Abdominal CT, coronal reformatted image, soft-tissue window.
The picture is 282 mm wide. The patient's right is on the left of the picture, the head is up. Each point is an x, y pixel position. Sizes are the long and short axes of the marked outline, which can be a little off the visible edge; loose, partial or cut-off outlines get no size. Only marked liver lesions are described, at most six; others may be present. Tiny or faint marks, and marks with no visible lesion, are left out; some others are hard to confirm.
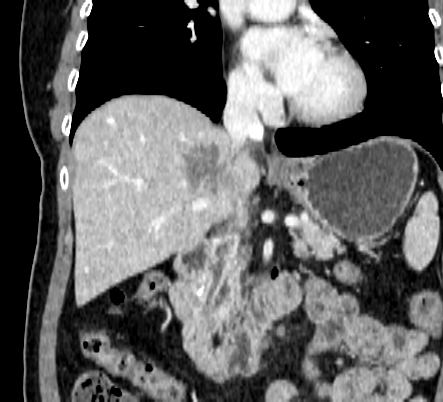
This plane shows a hypoattenuating mass in the liver, about 3.2 x 2.7 cm. It measures about 65 HU against about 135 HU in the liver around it. It is heterogeneous, ranging from about 40 to 100 HU.